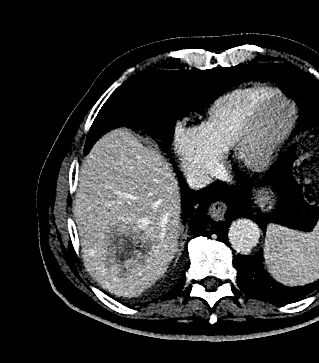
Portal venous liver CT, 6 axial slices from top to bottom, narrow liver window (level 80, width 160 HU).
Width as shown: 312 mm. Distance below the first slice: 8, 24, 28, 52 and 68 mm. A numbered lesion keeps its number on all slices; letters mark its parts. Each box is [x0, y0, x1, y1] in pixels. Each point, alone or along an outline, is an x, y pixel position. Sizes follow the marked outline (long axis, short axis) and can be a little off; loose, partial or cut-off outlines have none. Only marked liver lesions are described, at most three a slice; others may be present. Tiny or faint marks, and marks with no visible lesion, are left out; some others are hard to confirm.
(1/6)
(1) A hypoattenuating mass is seen in the right lobe, posteriorly; it measures about 5.1 x 4.7 cm on this slice. It measures about 70 HU against about 100 HU in the liver around it. Position: [105, 223, 152, 275].
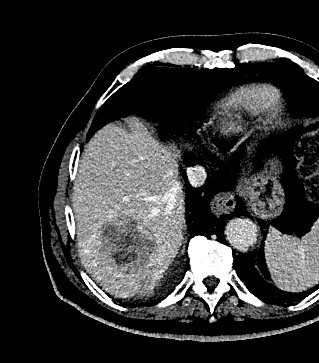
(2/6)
(1) Large hypoattenuating mass lesion in the right liver lobe. It measures about 75 HU against about 100 HU in the liver around it. Location on the image: (130, 247).
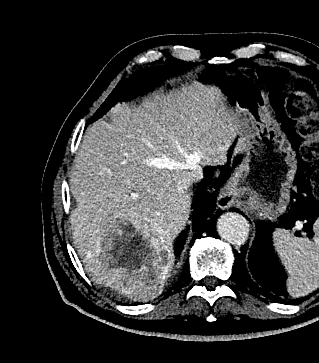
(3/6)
Two focal liver lesions are marked on this slice. (1) 8.7 x 6.6 cm oval hypoattenuating lesion in the right liver lobe, within [100, 215, 168, 300]. (2) Hypoattenuating lesion in the right liver lobe, at (73, 202). This slice passes near its upper end. Lesion 1's attenuation is about 75 HU; the adjacent liver is about 100 HU. It shows heterogeneous contrast enhancement, from about 40 to 110 HU.
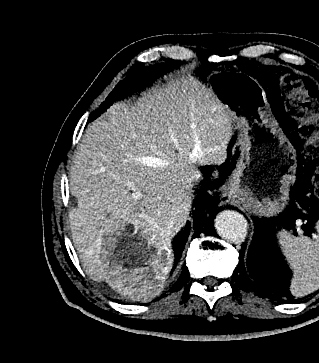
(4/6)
This slice shows two marked liver lesions. (1) Hypoattenuating mass, 8.6 x 6.7 cm, in the right liver lobe, within [100, 215, 169, 300]. (2) Hypoattenuating lesion, 1.0 x 0.8 cm, in the right hepatic lobe, within [69, 197, 77, 206]. Lesion 1's attenuation is about 75 HU; the adjacent liver is about 100 HU. It enhances unevenly, from about 40 to 110 HU.
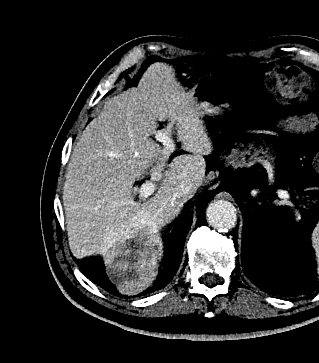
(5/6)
(1) Large hypoattenuating lesion in the right hepatic lobe, abutting the liver capsule. Its attenuation is about 85 HU; the adjacent liver is about 105 HU. It shows heterogeneous contrast enhancement, from about 50 to 120 HU. Location on the image: (132, 254).
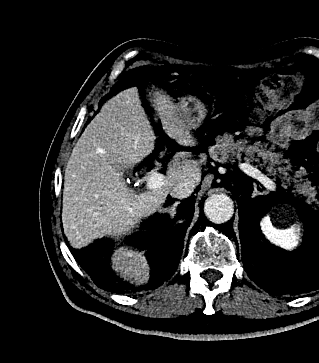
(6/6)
(1) This slice shows a slightly hypoattenuating mass lesion in the right liver lobe, posteriorly, subcapsular. This slice passes near its lower end. Its attenuation is about 80 HU; the adjacent liver is about 95 HU. Position: (130, 263).
Conclusion: The scan holds two marked liver lesions in the right lobe.